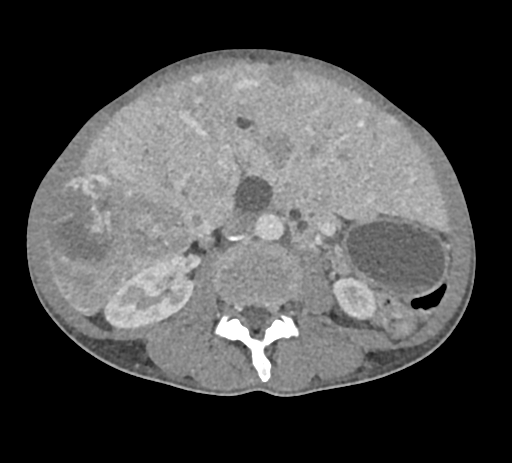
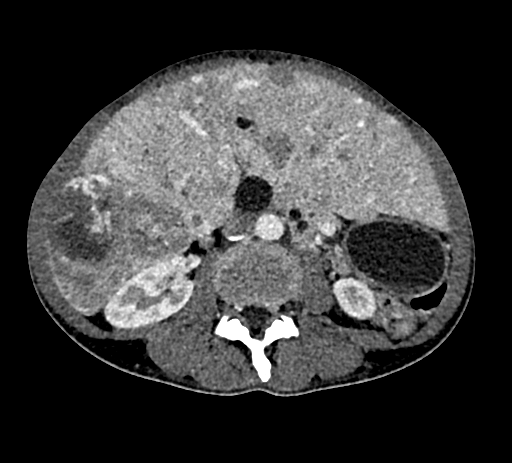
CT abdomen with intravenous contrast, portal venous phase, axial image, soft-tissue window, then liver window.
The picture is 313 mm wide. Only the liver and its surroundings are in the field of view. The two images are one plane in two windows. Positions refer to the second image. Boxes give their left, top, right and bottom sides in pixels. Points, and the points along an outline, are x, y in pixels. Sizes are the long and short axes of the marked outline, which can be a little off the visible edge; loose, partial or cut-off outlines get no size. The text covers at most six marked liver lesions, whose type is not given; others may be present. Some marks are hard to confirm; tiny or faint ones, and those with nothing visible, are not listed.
Findings: At least seven marked liver lesions are seen on this slice. (1) 87 x 54 mm hypoattenuating mass in the right lobe, outline (98, 175) (105, 176) (128, 198) (141, 196) (160, 200) (178, 210) (187, 222) (185, 246) (160, 258) (141, 256) (124, 243) (117, 245) (99, 261) (70, 260) (57, 253) (51, 245) (47, 233) (47, 218) (51, 208) (66, 190) (77, 184) (89, 185) (87, 180). (2) Oval hypoattenuating focal lesion, in the liver, at (276, 143). It is larger on the slices below. (3) Faintly hypoattenuating lesion, in the right liver lobe, at (86, 284). (4) 15 x 11 mm hypoattenuating lesion in the left hepatic lobe, outline (273, 66) (288, 66) (292, 70) (292, 78) (285, 83) (273, 82) (269, 78) (269, 70). (5) Hypoattenuating lesion, in the liver, at (220, 188). (6) Hypoattenuating focal lesion in the left hepatic lobe, at (342, 156). Lesion 1 measures about 75 HU against about 105 HU in the liver around it. It is partially enhancing, ranging from about 35 to 120 HU.
Summary: Multiple liver lesions in both lobes, up to 8.7 cm here. All are hypoattenuating to the liver.